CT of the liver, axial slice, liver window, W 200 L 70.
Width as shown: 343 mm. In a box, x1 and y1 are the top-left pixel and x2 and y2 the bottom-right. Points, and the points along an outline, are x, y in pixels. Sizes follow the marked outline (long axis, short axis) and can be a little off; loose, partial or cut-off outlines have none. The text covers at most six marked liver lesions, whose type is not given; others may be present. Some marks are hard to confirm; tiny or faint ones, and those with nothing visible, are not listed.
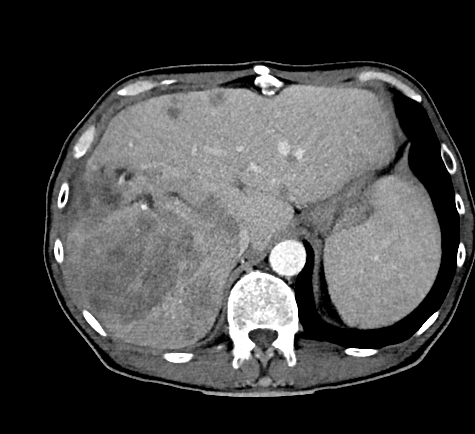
Description: There are at least seven marked areas on this slice; they are parts of at least four liver lesions. (1a) Slightly hypoattenuating part, 97 by 65 mm, in the right hepatic lobe, outline 142,210 154,213 171,210 192,222 197,229 195,240 199,245 199,256 186,266 174,292 144,318 125,319 110,312 96,311 90,306 86,293 74,281 73,270 85,248 98,250 104,237 119,235. (1b) 38 by 33 mm hypoattenuating part in the right hepatic lobe, outline 98,171 108,172 111,174 115,186 122,195 123,203 119,208 111,212 101,220 91,222 88,220 79,206 79,194 81,185 95,172. (1c) Hypoattenuating part, 42 by 26 mm, in the liver, outline 208,194 213,194 216,196 225,207 227,214 232,217 239,225 239,231 235,243 230,247 223,246 215,241 207,239 205,232 212,226 212,224 209,221 197,218 192,211 193,205. (1d) Mildly hypoattenuating part, 23 by 17 mm, mainly in the right lobe, outline 204,280 208,284 209,293 213,304 213,308 206,312 194,309 189,302 190,287 194,283. (2) Hypoattenuating lesion in the liver, at (174, 110). This slice passes near its upper end. (3) Hypoattenuating lesion, 11 by 11 mm, in the left liver lobe, outline 216,92 222,94 223,101 220,105 213,106 209,101 209,97. Part 1a is hypoattenuating to the liver parenchyma by about 15 HU (60 versus 75 HU).
Conclusion: Multiple liver lesions in both lobes, up to 9.7 cm here. All are hypoattenuating to the liver.